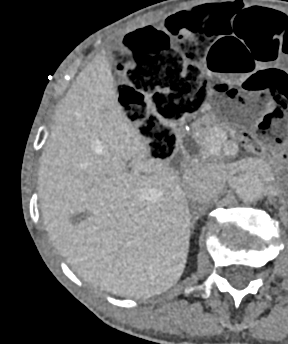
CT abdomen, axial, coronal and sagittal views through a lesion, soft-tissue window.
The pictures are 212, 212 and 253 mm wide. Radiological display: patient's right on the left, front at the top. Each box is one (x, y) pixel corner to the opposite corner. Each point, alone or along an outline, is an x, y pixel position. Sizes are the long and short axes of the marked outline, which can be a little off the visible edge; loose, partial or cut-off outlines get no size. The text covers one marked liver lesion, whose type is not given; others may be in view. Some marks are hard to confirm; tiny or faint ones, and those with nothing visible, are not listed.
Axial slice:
Ovoid hypoattenuating focal lesion in the right liver lobe, about 16 by 8 mm. Its attenuation is about 40 HU; the adjacent liver is about 105 HU. Its margin is well defined. Its edge follows 80,211 87,211 89,215 84,220 73,224 69,219 70,216.
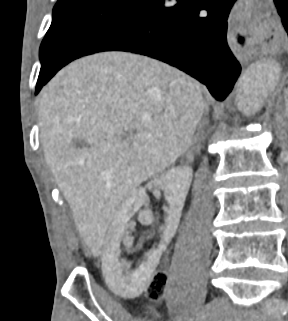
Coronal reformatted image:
14 by 7 mm. Outline: 74,138 84,139 89,144 89,146 72,146 71,140.
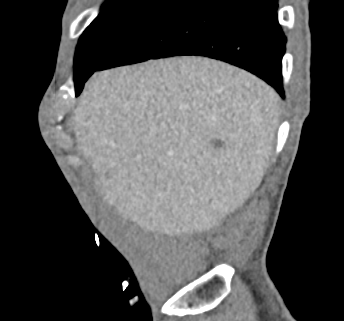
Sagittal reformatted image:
11 by 7 mm. Its edge follows 212,139 220,139 222,140 224,145 222,147 214,147 211,143.
IMPRESSION: The lesion spans 15 mm transverse, 10 mm anteroposterior and 8 mm craniocaudal, volume about 0.6 mL.